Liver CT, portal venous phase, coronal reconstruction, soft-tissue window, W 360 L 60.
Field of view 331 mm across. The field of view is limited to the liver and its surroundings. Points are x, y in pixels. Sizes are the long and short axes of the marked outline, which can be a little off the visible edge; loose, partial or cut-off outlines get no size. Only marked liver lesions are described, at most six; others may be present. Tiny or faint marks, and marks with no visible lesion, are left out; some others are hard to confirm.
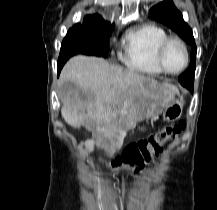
This plane shows at least two marked areas that join into one lesion outside it. (1a) Large hypoattenuating part, mostly in the left hepatic lobe, at (133, 100). (1b) Hypoattenuating part, 66 x 44 mm, in the liver, at (78, 99). Part 1a measures about 75 HU against about 100 HU in the liver around it. It could be a cluster of lesions or two adjacent lesions that have merged.